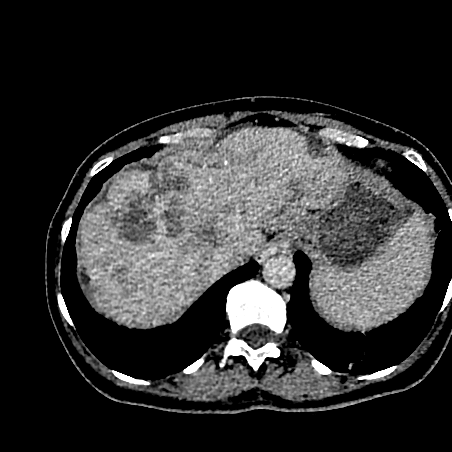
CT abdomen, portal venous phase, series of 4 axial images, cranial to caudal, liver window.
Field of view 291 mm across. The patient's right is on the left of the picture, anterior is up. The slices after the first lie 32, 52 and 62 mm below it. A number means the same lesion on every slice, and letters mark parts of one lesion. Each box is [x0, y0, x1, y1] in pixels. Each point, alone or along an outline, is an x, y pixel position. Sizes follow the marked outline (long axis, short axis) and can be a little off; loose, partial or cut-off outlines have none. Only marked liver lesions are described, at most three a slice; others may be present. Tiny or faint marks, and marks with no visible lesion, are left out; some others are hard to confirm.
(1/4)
This slice shows at least three marked areas, which belong to at least two liver lesions. (1a) Hypoattenuating part, 60 x 42 mm, mainly in the right lobe, within [109, 160, 191, 244]. (2) Hypoattenuating lesion, in the left lobe, at (295, 191). This slice passes near its upper end. (1b) Hypoattenuating part, in the liver, at (201, 232). Part 1a's attenuation is about 60 HU; the adjacent liver is about 90 HU. It is partially enhancing, ranging from about 25 to 100 HU.
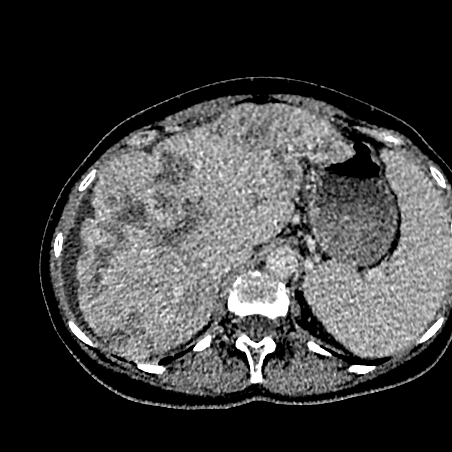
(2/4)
At least two marked liver lesions are seen on this slice. (1) Large hypoattenuating mass lesion, mostly in the right hepatic lobe, at (129, 211). (2) Hypoattenuating mass in the left hepatic lobe, at (256, 129). Lesion 1 is hypoattenuating to the liver parenchyma by about 30 HU (60 versus 90 HU). It enhances only in part, measuring from about 30 to 95 HU.
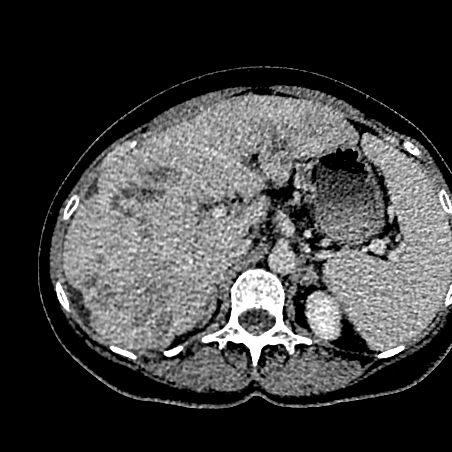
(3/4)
There are at least five marked areas on this slice; they are parts of at least three liver lesions. (1) Hypoattenuating mass lesion mostly in the right hepatic lobe, at (127, 202). (3a) Faintly hypoattenuating part, in the right lobe, at (149, 305). (2) Hypoattenuating mass lesion in the left lobe, at (276, 141). Lesion 1 is hypoattenuating to the liver parenchyma by about 35 HU (60 versus 95 HU). It enhances only in part, measuring from about 30 to 100 HU.
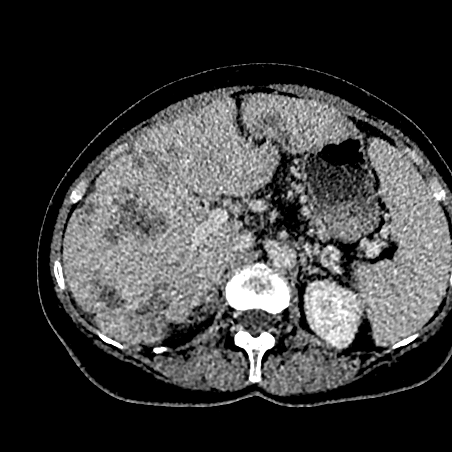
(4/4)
This slice shows at least six marked areas, which belong to at least three liver lesions. (1a) Hypoattenuating part, 42 x 34 mm, in the right liver lobe, within [103, 188, 166, 242]. (3a) Hypoattenuating part, in the right liver lobe, at (153, 311). (2) Hypoattenuating lesion, in the left hepatic lobe, at (271, 127). This slice passes near its lower end. Part 1a measures about 60 HU against about 95 HU in the liver around it. It is partially enhancing, ranging from about 25 to 95 HU.
Conclusion: Marked liver lesions in both lobes; areas that are separate on one slice join above or below it.